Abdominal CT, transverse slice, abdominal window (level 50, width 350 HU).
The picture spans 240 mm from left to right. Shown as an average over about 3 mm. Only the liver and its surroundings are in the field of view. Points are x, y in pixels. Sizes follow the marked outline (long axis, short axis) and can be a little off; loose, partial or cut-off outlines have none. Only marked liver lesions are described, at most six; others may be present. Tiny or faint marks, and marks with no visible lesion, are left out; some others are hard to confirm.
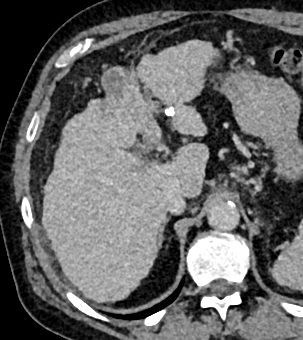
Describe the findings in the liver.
Hypoattenuating focal lesion in the liver, subcapsular.
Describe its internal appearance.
It measures about 55 HU against about 90 HU in the liver around it. It is heterogeneous, ranging from about 30 to 90 HU.
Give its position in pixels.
Location on the image: (117, 79).